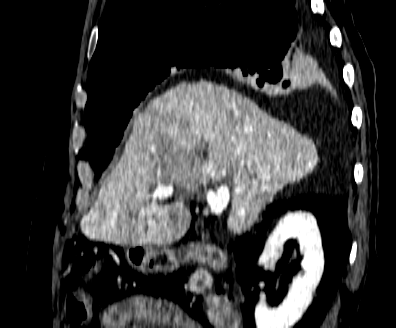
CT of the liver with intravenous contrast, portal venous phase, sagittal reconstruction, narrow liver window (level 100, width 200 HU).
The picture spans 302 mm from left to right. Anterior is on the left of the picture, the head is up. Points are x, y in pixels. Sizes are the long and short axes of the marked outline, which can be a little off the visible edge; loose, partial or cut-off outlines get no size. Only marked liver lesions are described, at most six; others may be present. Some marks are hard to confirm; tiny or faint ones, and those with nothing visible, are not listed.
On this image: This plane shows at least two marked liver lesions. (1) Large hypoattenuating lesion, in the liver, at (182, 152). (2) Hypoattenuating lesion in the right liver lobe, toward the back, at (250, 172). This plane passes near its edge. Lesion 1 measures about 110 HU against about 130 HU in the liver around it.
IMPRESSION: Multiple liver lesions.